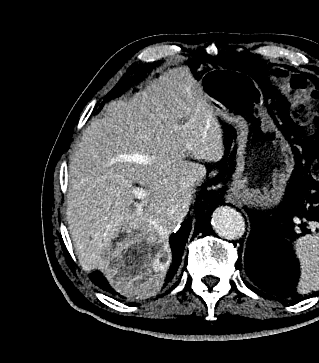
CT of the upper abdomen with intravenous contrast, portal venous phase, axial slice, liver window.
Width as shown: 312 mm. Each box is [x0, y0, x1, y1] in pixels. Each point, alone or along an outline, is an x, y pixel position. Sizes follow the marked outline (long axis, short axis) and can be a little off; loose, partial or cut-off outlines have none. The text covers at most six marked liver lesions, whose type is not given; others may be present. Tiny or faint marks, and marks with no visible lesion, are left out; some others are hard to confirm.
FINDINGS: There is a hypoattenuating mass in the right hepatic lobe, measuring about 79 by 66 mm. Its attenuation is about 80 HU; the adjacent liver is about 100 HU. It enhances unevenly, from about 45 to 110 HU. Its bounding box is [102, 217, 169, 297].
Impression: Hypoattenuating mass in the right hepatic lobe, 7.9 cm on this slice.